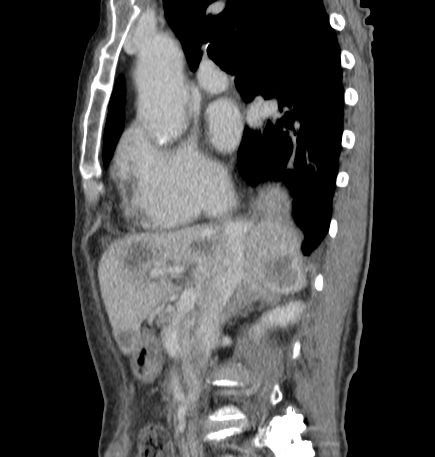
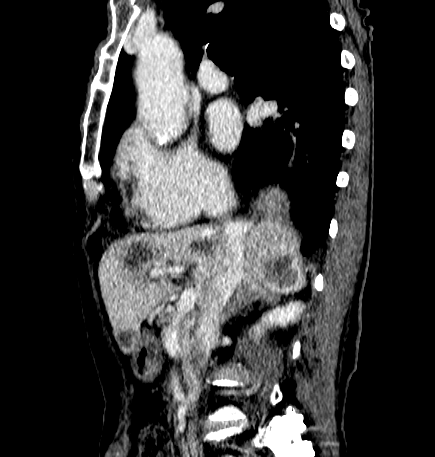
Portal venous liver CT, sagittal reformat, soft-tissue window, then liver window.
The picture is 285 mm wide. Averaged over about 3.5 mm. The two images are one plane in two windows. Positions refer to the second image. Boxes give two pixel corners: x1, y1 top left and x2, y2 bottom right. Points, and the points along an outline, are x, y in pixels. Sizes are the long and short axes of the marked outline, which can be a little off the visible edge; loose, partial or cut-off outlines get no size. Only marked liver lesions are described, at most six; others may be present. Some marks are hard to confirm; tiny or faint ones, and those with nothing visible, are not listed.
Findings: Four focal liver lesions are marked on this plane. (1) Hypoattenuating lesion in the liver, at (141, 261). (2) 23 by 22 mm rounded hypoattenuating lesion in the liver, within x1=265 y1=255 x2=295 y2=288. (3) Ovoid poorly enhancing, hypoattenuating lesion, 16 by 12 mm, in the liver, within x1=191 y1=238 x2=214 y2=254. (4) 12 by 10 mm poorly enhancing, hypoattenuating lesion in the liver, within x1=118 y1=330 x2=134 y2=346. Lesion 1 measures about 65 HU against about 100 HU in the liver around it. It enhances only in part, measuring from about 35 to 105 HU.
Summary: Four liver lesions on this plane. All are hypoattenuating to the liver.